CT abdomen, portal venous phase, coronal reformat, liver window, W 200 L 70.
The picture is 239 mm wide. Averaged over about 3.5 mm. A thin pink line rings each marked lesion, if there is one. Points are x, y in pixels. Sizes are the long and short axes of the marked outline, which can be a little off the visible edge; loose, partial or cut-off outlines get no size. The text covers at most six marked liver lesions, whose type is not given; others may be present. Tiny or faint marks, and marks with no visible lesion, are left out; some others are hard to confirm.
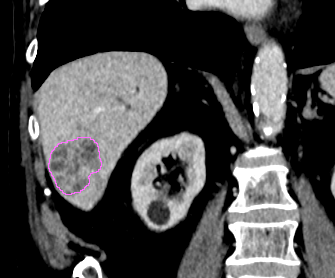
Findings: This plane shows a hypoattenuating lesion in the right liver lobe, about 4.3 x 3.5 cm. It measures about 70 HU against about 100 HU in the liver around it. It shows heterogeneous contrast enhancement, from about 40 to 95 HU.
Impression: Hypoattenuating lesion, 4.3 cm, in the right liver lobe.